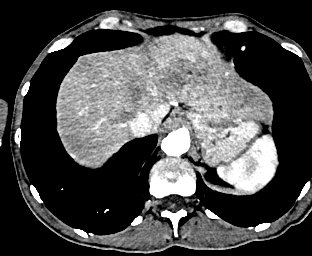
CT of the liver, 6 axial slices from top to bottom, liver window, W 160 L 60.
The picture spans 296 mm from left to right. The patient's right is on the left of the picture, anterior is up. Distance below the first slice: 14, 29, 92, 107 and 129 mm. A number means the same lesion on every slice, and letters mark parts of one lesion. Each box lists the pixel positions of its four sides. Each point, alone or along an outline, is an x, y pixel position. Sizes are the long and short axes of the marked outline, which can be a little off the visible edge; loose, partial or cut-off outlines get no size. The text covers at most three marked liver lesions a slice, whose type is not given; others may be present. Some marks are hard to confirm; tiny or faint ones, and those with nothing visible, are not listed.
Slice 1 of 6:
(1) A large lobulated mildly hypoattenuating mass lesion is seen in the left liver lobe. Its attenuation is about 75 HU; the adjacent liver is about 90 HU. It could be a cluster of lesions or two adjacent lesions that have merged. Location on the image: (185, 73).
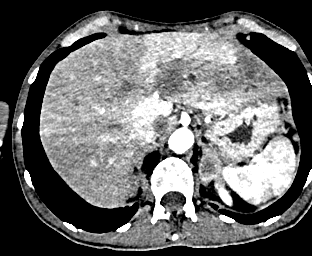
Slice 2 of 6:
This slice shows two marked liver lesions. (1) Large hypoattenuating mass lesion in the left hepatic lobe, at (248, 73). (2) Hypoattenuating lesion, 1.9 x 1.6 cm, in the liver, within left=152, top=116, right=168, bottom=135. Lesion 1's attenuation is about 65 HU; the adjacent liver is about 100 HU. It could be a cluster of lesions or two adjacent lesions that have merged.
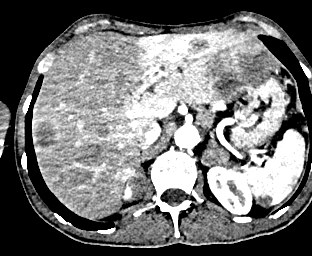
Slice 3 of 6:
This slice shows three marked liver lesions. (1) Hypoattenuating mass, 6.8 x 4.7 cm, in the left hepatic lobe, within left=205, top=49, right=275, bottom=99. (3) 2.5 x 1.9 cm hypoattenuating lesion in the right lobe, within left=35, top=122, right=55, bottom=147. (4) 1.8 x 1.3 cm lesion in the left lobe, within left=190, top=38, right=207, bottom=52. Lesion 1 is hypoattenuating to the liver parenchyma by about 40 HU (65 versus 105 HU).
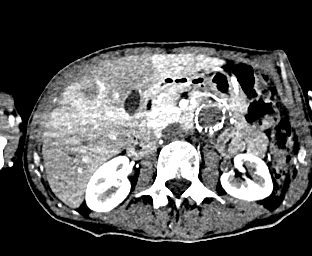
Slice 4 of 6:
(5) There is a rounded hypoattenuating lesion in the right lobe. It is larger on the slices below. It is hypoattenuating to the liver parenchyma by about 35 HU (65 versus 100 HU). It lies at (91, 91).
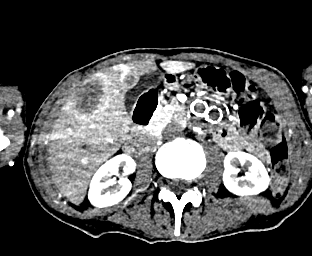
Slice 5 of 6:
Two focal liver lesions are marked on this slice. (5) Hypoattenuating lesion, 3.6 x 2.8 cm, in the right liver lobe, within left=73, top=80, right=103, bottom=114. (6) Rounded hypoattenuating lesion, 1.3 x 1.2 cm, in the liver, within left=125, top=74, right=136, bottom=86. Lesion 5's attenuation is about 55 HU; the adjacent liver is about 100 HU.
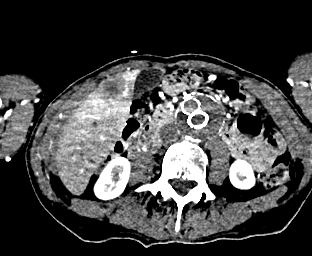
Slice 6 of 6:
Two marked liver lesions are seen on this slice. (7) Hypoattenuating lesion, 2.6 x 2.2 cm, mainly in the right lobe, within left=101, top=75, right=125, bottom=99. (8) Hypoattenuating focal lesion, 0.4 cm, in the right liver lobe, within left=93, top=122, right=96, bottom=125. At this size, lesion 8 is too small to characterize. Lesion 7 measures about 60 HU against about 85 HU in the liver around it.
Impression: These slices show eight marked liver lesions in both lobes.